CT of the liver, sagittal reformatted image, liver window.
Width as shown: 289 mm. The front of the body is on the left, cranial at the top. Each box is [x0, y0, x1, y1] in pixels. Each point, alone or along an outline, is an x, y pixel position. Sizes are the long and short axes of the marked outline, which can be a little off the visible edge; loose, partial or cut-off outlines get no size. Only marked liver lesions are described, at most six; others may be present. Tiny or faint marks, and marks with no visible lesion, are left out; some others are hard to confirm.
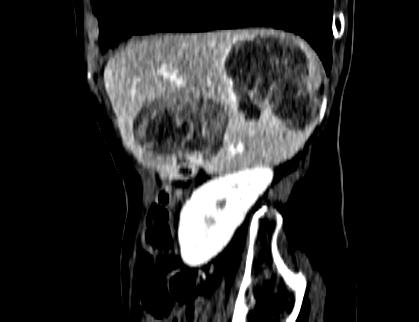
{"findings": "This plane shows two marked liver lesions. (1) Hypoattenuating lesion, 7.6 x 5.9 cm, in the right liver lobe, within [226, 35, 316, 130]. (2) Large hypoattenuating mass lesion in the right lobe, at (173, 128).", "appearance": "Lesion 1 measures about 55 HU against about 145 HU in the liver around it. Its attenuation is heterogeneous, from about 35 to 100 HU.", "impression": "Two liver lesions in the right lobe on this plane."}